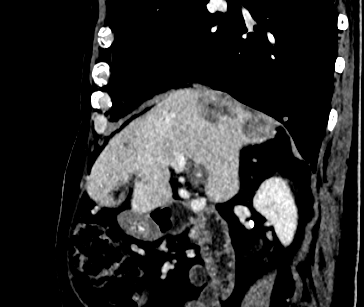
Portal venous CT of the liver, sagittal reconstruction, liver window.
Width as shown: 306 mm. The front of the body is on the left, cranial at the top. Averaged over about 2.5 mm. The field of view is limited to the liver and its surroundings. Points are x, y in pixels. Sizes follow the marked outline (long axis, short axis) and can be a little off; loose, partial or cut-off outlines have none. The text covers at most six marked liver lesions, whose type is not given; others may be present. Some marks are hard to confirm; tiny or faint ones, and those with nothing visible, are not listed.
Description: This plane shows two marked areas that join into one lesion outside it. (1a) Ovoid hypoattenuating part, 3.4 x 2.2 cm, mostly in the right hepatic lobe, at (213, 110). (1b) Round hypoattenuating part, 2.4 x 2.2 cm, in the right hepatic lobe, posteriorly, subcapsular, at (256, 126). Part 1a is hypoattenuating to the liver parenchyma by about 30 HU (65 versus 95 HU).